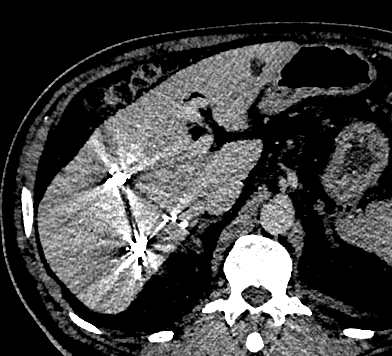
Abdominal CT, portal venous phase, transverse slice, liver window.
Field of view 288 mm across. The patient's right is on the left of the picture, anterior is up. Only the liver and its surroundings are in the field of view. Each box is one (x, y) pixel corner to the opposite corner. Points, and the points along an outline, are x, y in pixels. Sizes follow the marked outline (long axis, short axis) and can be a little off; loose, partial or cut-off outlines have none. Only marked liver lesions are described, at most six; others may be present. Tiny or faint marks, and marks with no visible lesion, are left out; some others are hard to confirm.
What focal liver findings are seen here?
This slice shows a round hypoattenuating lesion in the left lobe, about 14 x 12 mm.
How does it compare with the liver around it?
It is hypoattenuating to the liver parenchyma by about 80 HU (5 versus 85 HU). It is well defined.
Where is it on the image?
Its edge follows 253,58 257,58 264,62 264,67 259,75 253,75 251,73 250,62.